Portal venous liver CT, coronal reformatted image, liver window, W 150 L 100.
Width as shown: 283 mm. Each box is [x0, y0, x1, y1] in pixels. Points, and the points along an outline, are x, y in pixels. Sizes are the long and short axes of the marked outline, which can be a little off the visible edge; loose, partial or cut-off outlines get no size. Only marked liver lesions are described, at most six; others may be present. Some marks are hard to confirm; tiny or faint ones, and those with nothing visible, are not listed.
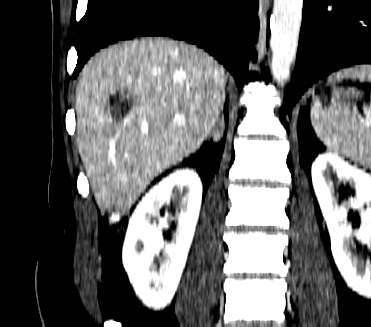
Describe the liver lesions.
This plane shows two marked liver lesions. (1) Round hypoattenuating, poorly enhancing lesion, 2.2 x 2.0 cm, in the right lobe, outline 115,91 126,91 126,94 130,95 130,97 132,98 131,109 129,110 129,113 125,114 125,117 112,117 112,114 108,109 107,102 109,95 114,95. (2) Hyperattenuating lesion, in the right liver lobe, at (113, 216).
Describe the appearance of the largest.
Lesion 1's attenuation is about 60 HU; the adjacent liver is about 125 HU.